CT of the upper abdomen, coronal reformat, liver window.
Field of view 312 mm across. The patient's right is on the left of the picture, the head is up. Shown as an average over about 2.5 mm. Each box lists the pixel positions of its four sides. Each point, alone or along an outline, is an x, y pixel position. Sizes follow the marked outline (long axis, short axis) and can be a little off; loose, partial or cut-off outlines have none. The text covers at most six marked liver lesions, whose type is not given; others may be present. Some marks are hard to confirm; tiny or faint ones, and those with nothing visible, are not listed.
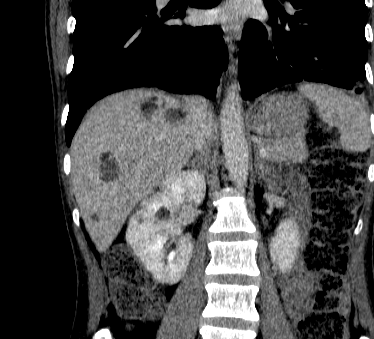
- Findings: Four marked liver lesions are seen on this plane. (1) 25 x 18 mm ovoid hypoattenuating lesion in the right hepatic lobe, within left=98, top=152, right=120, bottom=181. (2) 19 x 14 mm ovoid hypoattenuating focal lesion in the liver, within left=164, top=107, right=186, bottom=124. (3) 19 x 14 mm oval hypoattenuating focal lesion in the right lobe, within left=140, top=96, right=157, bottom=117. (4) Hypoattenuating focal lesion, in the right liver lobe, at (94, 217). Only its margin lies in this plane.
- Appearance: Lesion 1's attenuation is about 40 HU; the adjacent liver is about 90 HU.
- Impression: Four liver lesions, the largest 2.5 cm on this plane. All are hypoattenuating to the liver.